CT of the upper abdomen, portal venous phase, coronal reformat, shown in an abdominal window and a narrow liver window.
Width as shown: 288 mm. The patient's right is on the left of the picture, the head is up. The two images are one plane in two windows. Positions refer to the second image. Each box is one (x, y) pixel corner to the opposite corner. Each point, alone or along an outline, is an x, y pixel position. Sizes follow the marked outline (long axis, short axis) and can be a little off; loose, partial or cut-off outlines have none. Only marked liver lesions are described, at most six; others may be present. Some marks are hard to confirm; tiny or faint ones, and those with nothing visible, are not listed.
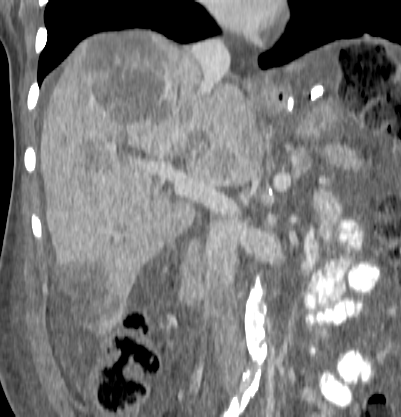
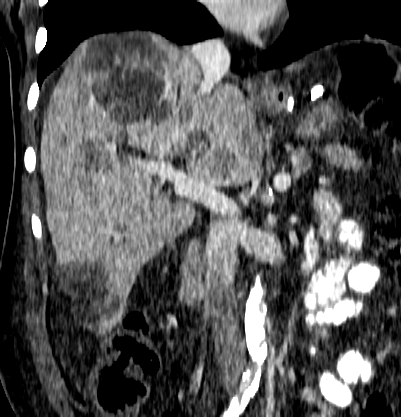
Findings: There are six marked areas on this plane; they are parts of five liver lesions. (1a) Lobulated hypoattenuating, poorly enhancing part, 9.2 x 6.2 cm overall, mainly in the right lobe, subcapsular, outline 122,31 148,33 152,41 164,50 162,99 171,103 176,111 190,109 189,119 180,119 174,113 171,119 159,124 153,121 120,124 98,105 90,78 83,69 86,45 89,39 101,33. (2) Hypoattenuating mass, 5.5 x 4.4 cm, in the right lobe, outline 76,259 87,259 88,262 103,264 108,273 110,286 119,298 118,311 109,319 103,319 98,325 84,325 83,322 77,322 65,311 67,298 58,297 57,294 55,273 58,264 75,262. (1b) Hypoattenuating part, 4.1 x 2.2 cm overall, in the liver, outline 192,131 204,131 215,147 229,147 232,150 235,156 235,163 227,177 214,177 211,174 206,155 198,155 197,152 185,152 184,145 187,136. (3) Hypoattenuating lesion, in the right hepatic lobe, at (93, 160). Only its margin lies in this plane. (4) 0.8 cm hypoattenuating lesion in the right liver lobe, outline 61,136 68,136 69,144 63,146 60,141. (5) Hypoattenuating lesion, in the right hepatic lobe, at (122, 136). Part 1a measures about 50 HU against about 100 HU in the liver around it. It may consist of adjoining lesions.
Impression: Multiple liver lesions, up to 9.2 cm here. All are hypoattenuating to the liver.